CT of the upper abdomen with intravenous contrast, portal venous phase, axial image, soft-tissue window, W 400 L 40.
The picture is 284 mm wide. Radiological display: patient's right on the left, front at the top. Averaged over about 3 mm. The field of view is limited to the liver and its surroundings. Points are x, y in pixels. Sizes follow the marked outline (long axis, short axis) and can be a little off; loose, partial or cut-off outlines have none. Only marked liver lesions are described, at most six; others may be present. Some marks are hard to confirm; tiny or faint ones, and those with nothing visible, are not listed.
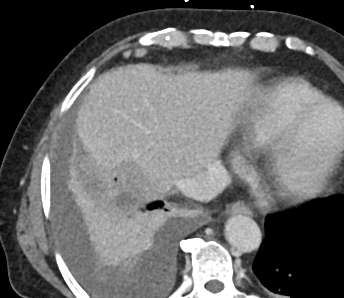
There is a large hypoattenuating lesion mostly in the right hepatic lobe. Its attenuation is about 70 HU; the adjacent liver is about 100 HU. It is partially enhancing, ranging from about 35 to 90 HU. Position: (124, 188).